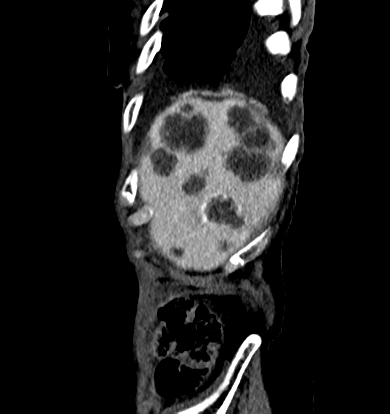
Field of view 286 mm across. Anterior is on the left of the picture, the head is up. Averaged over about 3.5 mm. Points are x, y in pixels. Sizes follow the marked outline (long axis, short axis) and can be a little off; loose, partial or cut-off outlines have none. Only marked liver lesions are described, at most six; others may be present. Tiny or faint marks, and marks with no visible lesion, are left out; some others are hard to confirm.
Liver CT, portal venous phase, sagittal reformat, narrow liver window (level 80, width 160 HU).
- Findings: This plane shows six marked areas, which belong to three liver lesions. (1a) Lobulated poorly enhancing, hypoattenuating part, 63 by 43 mm overall, in the right liver lobe, at (253, 157). (1b) Lobulated hypoattenuating, poorly enhancing part, 58 by 36 mm overall, in the right hepatic lobe, at (185, 131). (1c) 32 by 21 mm oval hypoattenuating part in the right lobe, at (221, 211). (1d) Ovoid hypoattenuating, poorly enhancing part, 23 by 17 mm, in the right hepatic lobe, at (195, 184). (2) Hypoattenuating lesion, in the right lobe, at (224, 246). This plane passes near its edge. (3) Hypoattenuating lesion, 8 mm, in the right liver lobe, at (178, 253). At this size, lesion 3 is too small to characterize.
- Appearance: Part 1a measures about 40 HU against about 100 HU in the liver around it. It could be a cluster of lesions or two adjacent lesions that have merged.
- Impression: Multiple liver lesions in the right lobe, up to 6.3 cm here. All are hypoattenuating to the liver.